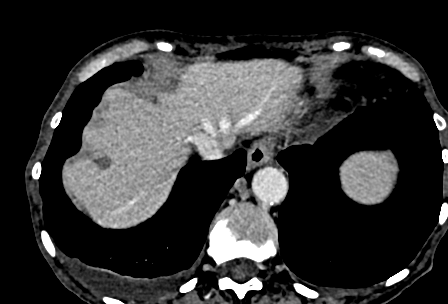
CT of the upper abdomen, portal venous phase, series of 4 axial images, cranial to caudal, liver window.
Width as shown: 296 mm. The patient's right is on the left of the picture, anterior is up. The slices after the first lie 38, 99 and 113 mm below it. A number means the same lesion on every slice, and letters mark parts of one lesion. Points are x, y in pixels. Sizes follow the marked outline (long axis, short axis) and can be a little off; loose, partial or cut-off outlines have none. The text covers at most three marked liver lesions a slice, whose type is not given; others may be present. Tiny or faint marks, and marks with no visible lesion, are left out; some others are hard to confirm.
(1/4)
(1) This slice shows a hypoattenuating, poorly enhancing focal lesion in the right hepatic lobe, about 13 x 11 mm. It measures about 50 HU against about 100 HU in the liver around it. Position: (102, 161).
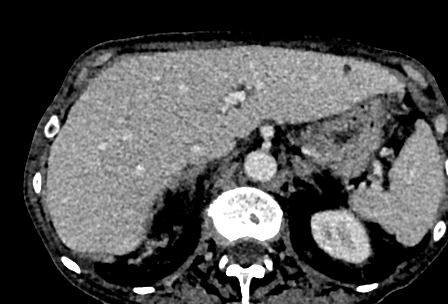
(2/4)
(2) A hypoattenuating lesion is seen in the left lobe; it measures about 7 mm on this slice. It is too small to characterize. It lies at (346, 68).
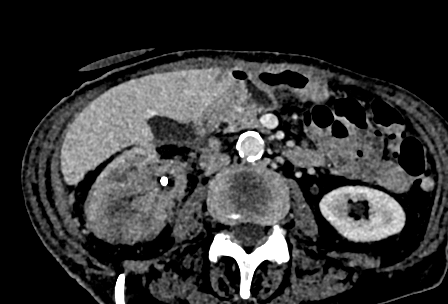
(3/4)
(3) There is a hypoattenuating lesion in the left hepatic lobe. Position: (220, 76).
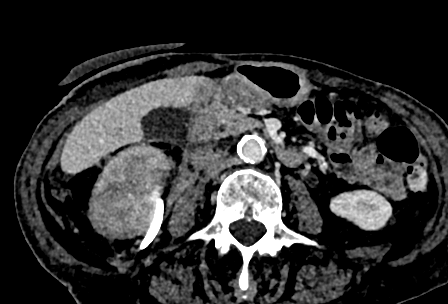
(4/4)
(4) Hypoattenuating lesion in the liver. Its attenuation is about 65 HU; the adjacent liver is about 90 HU. It lies at (201, 91).
Summary: These slices show four marked liver lesions in both lobes. The largest is 1.4 x 1.3 x 1.5 cm in extent (transverse x anteroposterior x craniocaudal), about 1 mL.